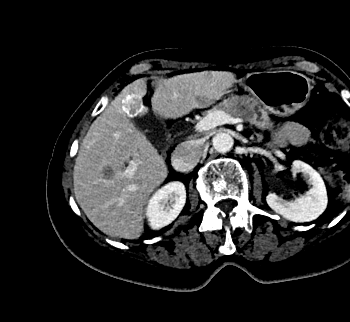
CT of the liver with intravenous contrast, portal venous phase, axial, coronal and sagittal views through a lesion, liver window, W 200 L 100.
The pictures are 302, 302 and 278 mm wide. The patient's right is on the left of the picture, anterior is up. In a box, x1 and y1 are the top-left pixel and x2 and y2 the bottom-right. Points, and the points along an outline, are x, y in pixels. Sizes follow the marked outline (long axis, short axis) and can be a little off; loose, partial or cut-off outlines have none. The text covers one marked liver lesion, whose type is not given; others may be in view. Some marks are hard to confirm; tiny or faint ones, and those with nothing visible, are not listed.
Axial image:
This slice shows a round hypoattenuating focal lesion in the right hepatic lobe, about 12 x 11 mm. It measures about 75 HU against about 110 HU in the liver around it. It lies within x1=102 y1=166 x2=114 y2=178.
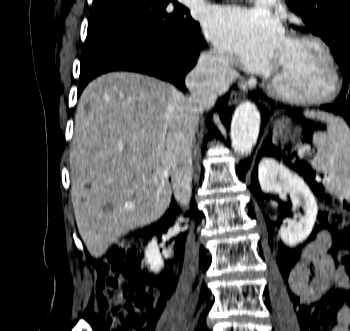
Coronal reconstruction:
11 x 10 mm. Position: x1=102 y1=202 x2=114 y2=212.
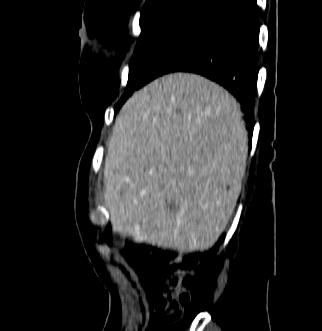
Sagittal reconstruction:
12 x 10 mm. Location on the image: x1=166 y1=202 x2=178 y2=212.
Summary: The lesion is 1.1 x 1.1 x 1.0 cm in extent (transverse x anteroposterior x craniocaudal), about 0.67 mL.